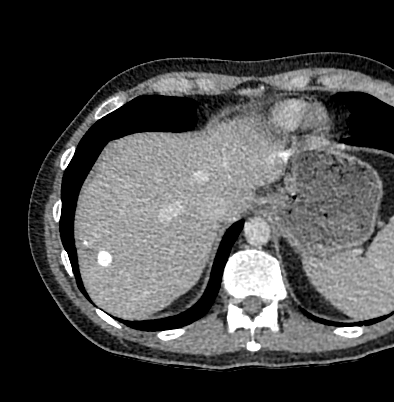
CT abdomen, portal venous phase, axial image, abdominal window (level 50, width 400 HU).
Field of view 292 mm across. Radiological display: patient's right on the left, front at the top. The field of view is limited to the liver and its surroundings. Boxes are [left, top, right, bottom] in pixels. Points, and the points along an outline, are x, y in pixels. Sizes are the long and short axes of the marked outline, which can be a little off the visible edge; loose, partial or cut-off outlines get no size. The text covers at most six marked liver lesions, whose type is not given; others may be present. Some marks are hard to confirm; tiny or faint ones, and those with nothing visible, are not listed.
- Findings: There is a round markedly hyperattenuating lesion in the right liver lobe, posteriorly, measuring about 1.0 x 0.9 cm.
- Appearance: A markedly hyperattenuating focus of over 300 HU lies within it at (102, 257).
- Position: 101,253 106,253 109,257 109,262 106,265 101,265 98,263 97,259.
- Impression: Round markedly hyperattenuating lesion in the right liver lobe, up to 1.0 cm here.